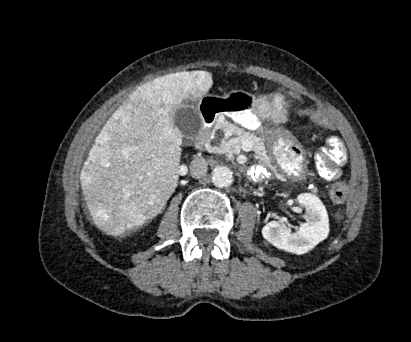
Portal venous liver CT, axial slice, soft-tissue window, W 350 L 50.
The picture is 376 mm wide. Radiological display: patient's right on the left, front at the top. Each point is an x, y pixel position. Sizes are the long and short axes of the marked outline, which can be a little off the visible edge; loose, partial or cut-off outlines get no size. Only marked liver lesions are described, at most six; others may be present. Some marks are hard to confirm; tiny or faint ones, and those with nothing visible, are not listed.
- Findings: A hyperattenuating lesion is seen in the right liver lobe.
- Position: (105, 214).
- Impression: Hyperattenuating lesion in the right liver lobe on this slice.